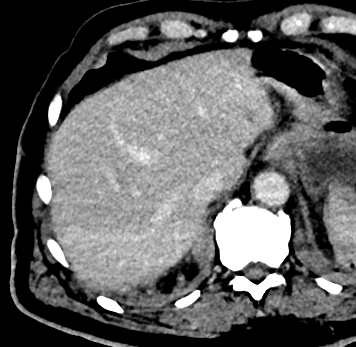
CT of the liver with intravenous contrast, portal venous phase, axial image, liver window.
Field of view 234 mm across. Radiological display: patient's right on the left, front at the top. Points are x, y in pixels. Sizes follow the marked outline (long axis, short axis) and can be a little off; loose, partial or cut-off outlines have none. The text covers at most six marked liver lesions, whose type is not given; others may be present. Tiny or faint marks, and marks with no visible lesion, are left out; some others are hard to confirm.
On this image: Hypoattenuating lesion in the liver, about 6 mm. It is too small to characterize. It lies at (249, 116).
Summary: Hypoattenuating lesion in the liver, up to 6 mm here.